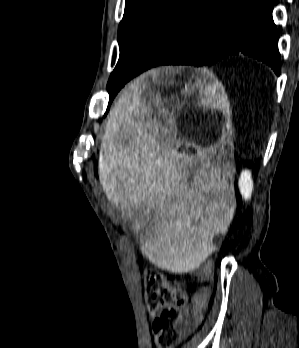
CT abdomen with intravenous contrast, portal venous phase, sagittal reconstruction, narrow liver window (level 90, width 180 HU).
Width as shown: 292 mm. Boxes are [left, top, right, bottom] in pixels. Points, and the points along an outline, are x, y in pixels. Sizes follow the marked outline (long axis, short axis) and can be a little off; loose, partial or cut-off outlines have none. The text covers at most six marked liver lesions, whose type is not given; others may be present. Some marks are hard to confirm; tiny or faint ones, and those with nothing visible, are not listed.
This plane shows at least four marked areas, which belong to at least three liver lesions. (1a) Large hypoattenuating part, in the right hepatic lobe, subcapsular, at (189, 111). (1b) 2.1 x 1.5 cm oval slightly hypoattenuating part in the right liver lobe, outline 123,127 131,127 133,129 133,136 129,146 122,146 121,144 119,144 117,140 118,135. (2) 1.4 x 1.1 cm ovoid hypoattenuating lesion in the right lobe, subcapsular, outline 217,233 221,233 221,235 223,236 223,241 221,245 214,245 213,243 213,238 214,236 217,235. (3) Hypoattenuating focal lesion in the right liver lobe, at (196, 222). Part 1a is hypoattenuating to the liver parenchyma by about 35 HU (55 versus 90 HU). It is partially enhancing, ranging from about 20 to 95 HU.